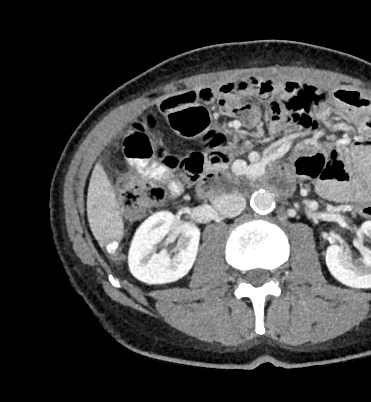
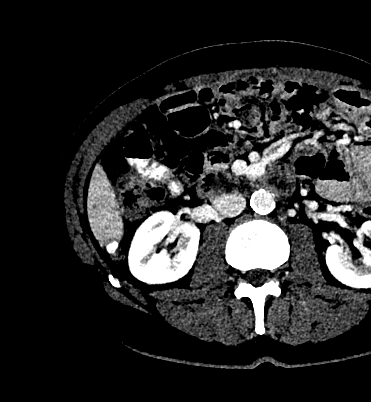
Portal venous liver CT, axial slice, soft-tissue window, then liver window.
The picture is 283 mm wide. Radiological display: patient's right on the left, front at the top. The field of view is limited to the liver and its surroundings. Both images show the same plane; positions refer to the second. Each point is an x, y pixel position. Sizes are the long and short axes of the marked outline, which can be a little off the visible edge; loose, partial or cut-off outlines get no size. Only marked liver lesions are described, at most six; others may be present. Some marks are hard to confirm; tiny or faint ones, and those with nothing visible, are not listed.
Description: This slice shows a rounded lesion in the right liver lobe, about 10 by 9 mm. It lies at (112, 247).
IMPRESSION: Rounded lesion in the right liver lobe, up to 1.0 cm here.